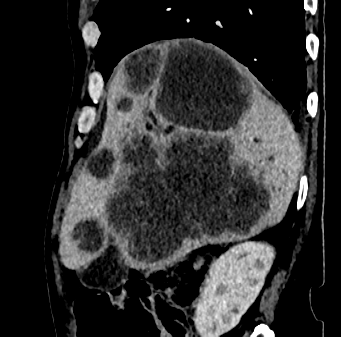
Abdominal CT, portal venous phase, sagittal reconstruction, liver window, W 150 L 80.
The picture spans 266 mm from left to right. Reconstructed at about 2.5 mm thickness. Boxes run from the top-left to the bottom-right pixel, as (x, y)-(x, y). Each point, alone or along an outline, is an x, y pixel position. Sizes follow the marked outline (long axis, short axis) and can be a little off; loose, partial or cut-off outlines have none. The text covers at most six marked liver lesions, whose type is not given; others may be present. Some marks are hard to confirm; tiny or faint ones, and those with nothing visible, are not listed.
Description: This plane shows four marked areas, which belong to two liver lesions. (1a) Large lobulated hypoattenuating part, in the right liver lobe, at (185, 186). (2) 28 by 25 mm hypoattenuating lesion mostly in the right hepatic lobe, outline (86, 219) (96, 220) (102, 228) (104, 234) (103, 246) (100, 250) (93, 252) (92, 254) (79, 249) (77, 242) (72, 237) (75, 225) (80, 221). (1b) Hypoattenuating part, 25 by 22 mm, mainly in the right lobe, outline (100, 148) (107, 148) (115, 156) (112, 172) (109, 176) (105, 178) (97, 178) (93, 176) (88, 171) (86, 165) (88, 157). (1c) 13 by 12 mm round hypoattenuating part in the right lobe, outline (122, 97) (128, 97) (131, 100) (130, 108) (126, 112) (123, 112) (122, 110) (117, 108) (117, 102). Part 1a's attenuation is about 30 HU; the adjacent liver is about 80 HU. It may consist of adjoining lesions.
Summary: Multiple liver lesions in the right lobe. All are hypoattenuating to the liver.